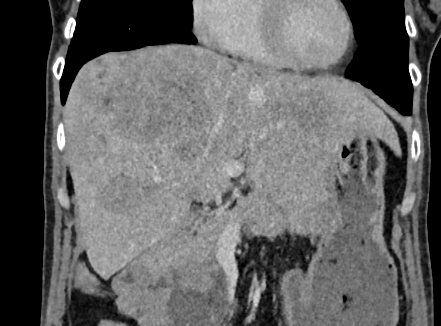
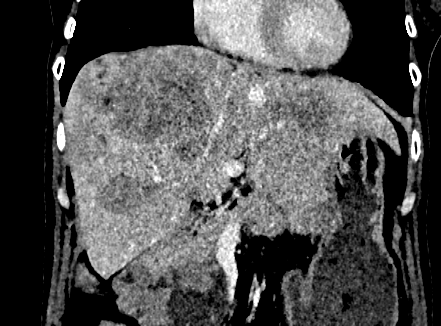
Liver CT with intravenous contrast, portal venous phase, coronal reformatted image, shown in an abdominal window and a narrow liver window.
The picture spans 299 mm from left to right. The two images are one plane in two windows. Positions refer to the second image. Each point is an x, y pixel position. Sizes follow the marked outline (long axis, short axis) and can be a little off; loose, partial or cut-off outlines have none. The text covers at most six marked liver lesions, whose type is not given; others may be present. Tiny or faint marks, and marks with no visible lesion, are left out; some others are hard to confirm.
This plane shows four marked areas, which belong to three liver lesions. (1a) Large lobulated hypoattenuating part in the liver, at (167, 101). (2) Hypoattenuating lesion, in the left lobe, at (311, 110). (1b) Hypoattenuating part, 4.0 x 2.6 cm, in the right liver lobe, at (119, 194). (3) Hypoattenuating lesion in the left lobe, at (321, 220). Only its margin lies in this plane. Part 1a measures about 75 HU against about 95 HU in the liver around it. It may consist of adjoining lesions.